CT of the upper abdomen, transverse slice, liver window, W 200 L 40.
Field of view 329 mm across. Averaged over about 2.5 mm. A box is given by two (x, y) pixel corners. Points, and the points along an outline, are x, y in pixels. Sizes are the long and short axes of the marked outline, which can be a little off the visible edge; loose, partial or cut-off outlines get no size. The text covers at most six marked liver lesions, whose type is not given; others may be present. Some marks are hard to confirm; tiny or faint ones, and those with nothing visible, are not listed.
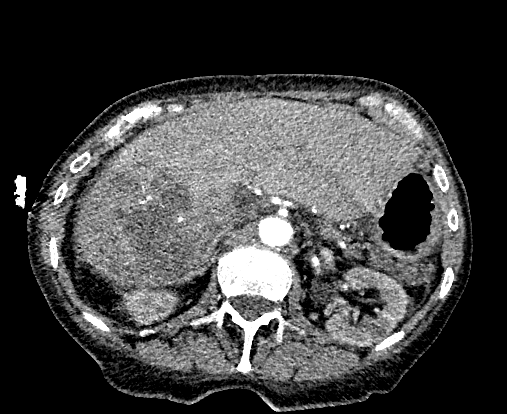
A large mass lesion is seen mainly in the right lobe. Location on the image: (152, 208).